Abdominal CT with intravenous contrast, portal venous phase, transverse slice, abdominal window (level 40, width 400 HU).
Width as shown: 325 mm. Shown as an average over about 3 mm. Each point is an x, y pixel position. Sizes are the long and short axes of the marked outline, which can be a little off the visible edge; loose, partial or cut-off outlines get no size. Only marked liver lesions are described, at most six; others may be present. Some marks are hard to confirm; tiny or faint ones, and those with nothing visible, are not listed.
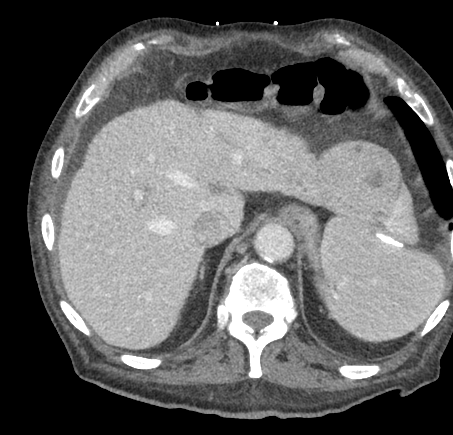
- Findings: Mass lesion with heterogeneous enhancement mostly in the left hepatic lobe, subcapsular, about 6.3 x 5.0 cm.
- Impression: Mass lesion with heterogeneous enhancement mostly in the left hepatic lobe, 6.3 cm on this slice.